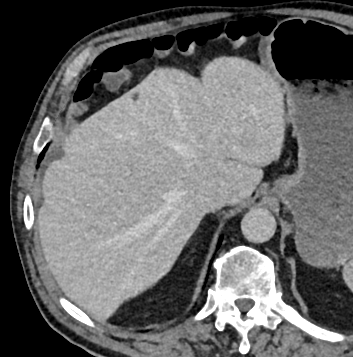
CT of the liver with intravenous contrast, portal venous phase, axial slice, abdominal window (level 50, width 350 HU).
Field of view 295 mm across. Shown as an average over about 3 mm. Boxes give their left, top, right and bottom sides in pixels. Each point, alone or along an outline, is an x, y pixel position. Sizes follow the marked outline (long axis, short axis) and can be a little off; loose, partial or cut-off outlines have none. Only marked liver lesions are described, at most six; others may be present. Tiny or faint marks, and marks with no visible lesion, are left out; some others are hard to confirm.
- Findings: There is a hypoattenuating focal lesion in the liver, measuring about 0.8 x 0.6 cm. It is too small to characterize.
- Position: (134, 92) (138, 93) (138, 98) (136, 100) (132, 99) (132, 94).
- Impression: Hypoattenuating focal lesion in the liver, 8 mm on this slice.